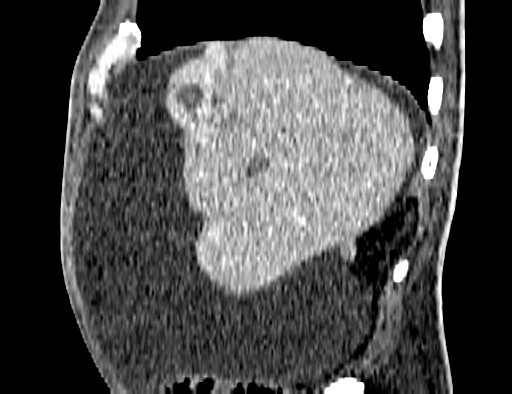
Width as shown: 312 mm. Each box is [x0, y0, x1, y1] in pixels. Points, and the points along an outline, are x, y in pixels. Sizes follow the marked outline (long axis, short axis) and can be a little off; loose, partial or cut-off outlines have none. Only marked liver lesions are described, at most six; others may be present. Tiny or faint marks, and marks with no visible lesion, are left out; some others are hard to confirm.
CT of the upper abdomen with intravenous contrast, portal venous phase, sagittal reformatted image, narrow liver window (level 50, width 150 HU).
FINDINGS: This plane shows at least three marked liver lesions. (1) Heterogeneously enhancing lesion in the right lobe, at (184, 92). This plane passes near its edge. (2) 16 x 11 mm hypoattenuating, poorly enhancing focal lesion in the right liver lobe, within [246, 158, 268, 176]. (3) Hyperattenuating lesion, in the right liver lobe, at (214, 232). Lesion 1 is partially enhancing, ranging from about 35 to 105 HU. It may consist of adjoining lesions.
IMPRESSION: Multiple liver lesions in the right lobe.